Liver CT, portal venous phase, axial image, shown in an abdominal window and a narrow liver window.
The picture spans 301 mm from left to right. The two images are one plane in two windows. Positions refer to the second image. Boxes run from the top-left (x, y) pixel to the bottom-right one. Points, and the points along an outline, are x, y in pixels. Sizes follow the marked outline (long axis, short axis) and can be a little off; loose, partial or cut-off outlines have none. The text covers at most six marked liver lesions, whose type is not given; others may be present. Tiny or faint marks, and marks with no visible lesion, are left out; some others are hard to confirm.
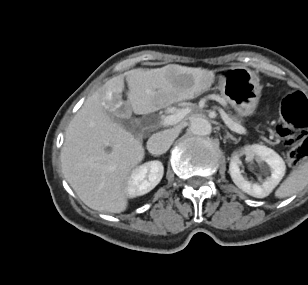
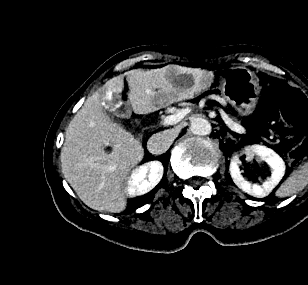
Three focal liver lesions are marked on this slice. (1) Hypoattenuating lesion, 48 x 26 mm overall, in the liver, outline 169,70 175,70 181,73 189,73 193,77 194,84 192,87 186,91 172,97 165,104 157,107 152,103 153,97 158,92 169,92 172,89 171,85 166,78 166,73. (2) Almost isoattenuating lesion, in the right hepatic lobe, toward the front, at (112, 100). (3) Hypoattenuating focal lesion, 7 mm, in the right lobe, outline 107,146 111,147 110,152 107,152 105,150 105,148. Lesion 1 is hypoattenuating to the liver parenchyma by about 25 HU (85 versus 110 HU). It may consist of adjoining lesions.